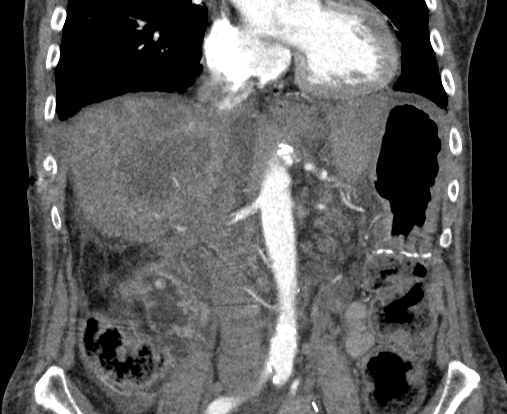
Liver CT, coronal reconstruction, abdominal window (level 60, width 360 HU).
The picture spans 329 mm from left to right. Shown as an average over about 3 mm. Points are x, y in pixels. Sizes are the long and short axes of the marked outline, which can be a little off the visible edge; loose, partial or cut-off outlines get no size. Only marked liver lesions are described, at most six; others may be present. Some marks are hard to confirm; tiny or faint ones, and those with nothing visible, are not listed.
FINDINGS: A large mass lesion is seen mainly in the right lobe. Position: (159, 170).
IMPRESSION: Large mass lesion mainly in the right lobe.